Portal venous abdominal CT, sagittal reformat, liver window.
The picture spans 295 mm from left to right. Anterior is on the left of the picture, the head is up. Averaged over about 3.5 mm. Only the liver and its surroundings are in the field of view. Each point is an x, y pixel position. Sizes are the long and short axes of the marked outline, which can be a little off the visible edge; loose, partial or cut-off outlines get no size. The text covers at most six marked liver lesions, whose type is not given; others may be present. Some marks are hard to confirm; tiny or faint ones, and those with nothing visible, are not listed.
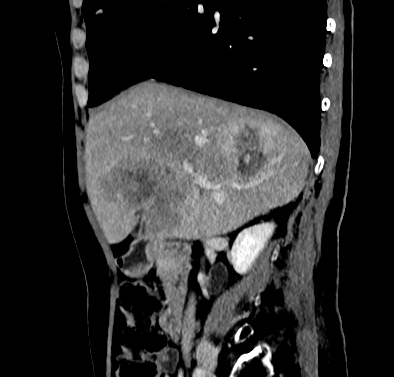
Findings: Two focal liver lesions are marked on this plane. (1) Large hypoattenuating lesion in the liver, at (149, 183). (2) Ovoid hypoattenuating, poorly enhancing lesion, in the right hepatic lobe, toward the back, at (250, 157). Only its margin lies in this plane. Lesion 1's attenuation is about 70 HU; the adjacent liver is about 90 HU. It could be a cluster of lesions or two adjacent lesions that have merged.
IMPRESSION: Two liver lesions on this plane.